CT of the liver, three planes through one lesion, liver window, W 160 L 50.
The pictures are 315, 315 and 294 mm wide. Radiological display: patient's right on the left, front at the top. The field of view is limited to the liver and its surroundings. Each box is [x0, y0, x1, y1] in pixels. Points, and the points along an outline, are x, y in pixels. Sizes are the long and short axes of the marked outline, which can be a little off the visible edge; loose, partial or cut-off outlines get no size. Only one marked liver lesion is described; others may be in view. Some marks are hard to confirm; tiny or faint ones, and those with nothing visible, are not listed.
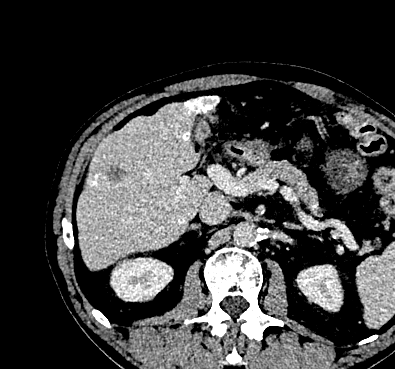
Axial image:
This slice shows a hyperattenuating lesion in the left liver lobe, about 26 x 13 mm. It is hyperattenuating to the liver parenchyma by about 60 HU (130 versus 70 HU). Position: [186, 95, 217, 110].
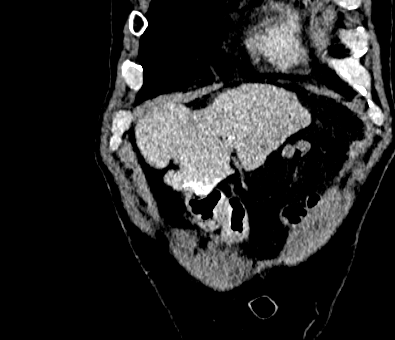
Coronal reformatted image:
Position: (203, 186).
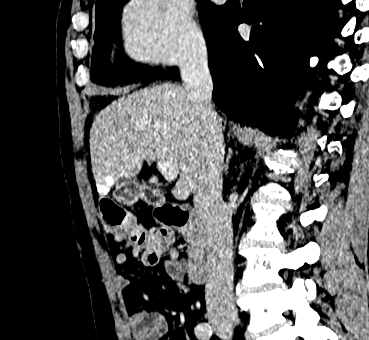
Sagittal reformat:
It lies at (102, 186).
IMPRESSION: Hyperattenuating lesion in the left liver lobe.